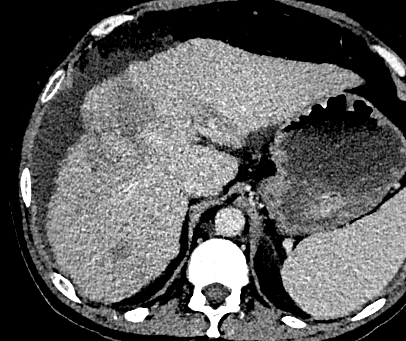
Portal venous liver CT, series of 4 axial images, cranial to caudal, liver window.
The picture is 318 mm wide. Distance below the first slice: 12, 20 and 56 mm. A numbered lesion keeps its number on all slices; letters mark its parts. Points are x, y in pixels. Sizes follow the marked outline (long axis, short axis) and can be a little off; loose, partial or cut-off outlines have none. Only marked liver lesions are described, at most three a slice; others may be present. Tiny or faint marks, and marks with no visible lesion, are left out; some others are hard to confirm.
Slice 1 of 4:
This slice shows at least two marked liver lesions. (1) Large slightly hypoattenuating mass lesion, in the liver, at (120, 112). (2) Hypoattenuating lesion, 20 by 15 mm, in the right lobe, toward the back, at (122, 250). Lesion 1 measures about 55 HU against about 70 HU in the liver around it.
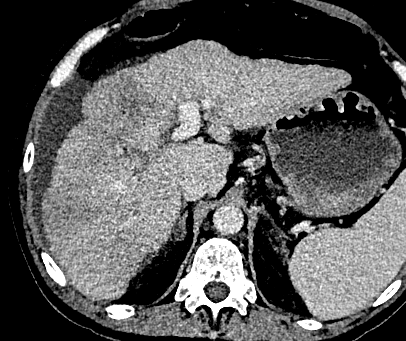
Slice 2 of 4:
(1) Large mass with heterogeneous contrast enhancement in the liver. Its outline is notched, as when neighboring lesions touch. It lies at (123, 106).
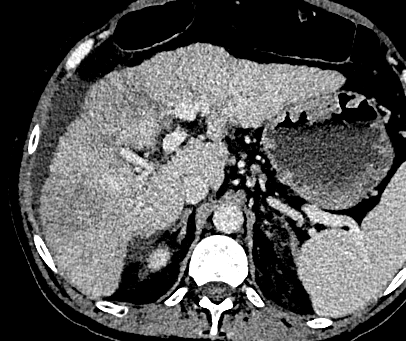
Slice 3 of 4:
This slice shows two marked liver lesions. (1) Large mass lesion with heterogeneous enhancement in the liver, at (133, 103). (3) Slightly hypoattenuating mass lesion, in the right lobe, at (78, 197). Lesion 1's outline is notched, as when neighboring lesions touch.
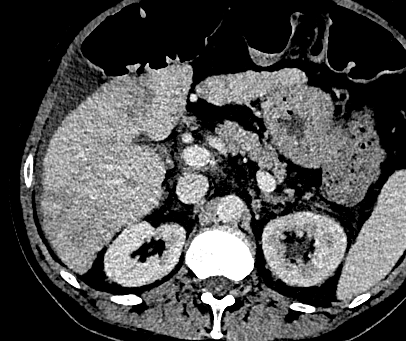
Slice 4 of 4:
(1) There is a round hypoattenuating mass in the liver. This slice passes near its lower end. Its attenuation is about 55 HU; the adjacent liver is about 75 HU. Location on the image: (135, 97).
Conclusion: Three marked liver lesions are seen on these slices.